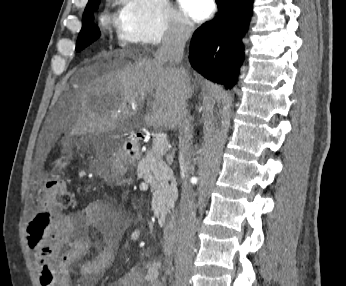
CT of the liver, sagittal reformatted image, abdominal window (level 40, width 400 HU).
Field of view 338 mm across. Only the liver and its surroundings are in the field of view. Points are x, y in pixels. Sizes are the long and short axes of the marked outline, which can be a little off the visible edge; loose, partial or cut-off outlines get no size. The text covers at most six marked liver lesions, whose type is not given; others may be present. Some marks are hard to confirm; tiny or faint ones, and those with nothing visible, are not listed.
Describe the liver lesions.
There is a rounded hypoattenuating mass lesion in the left hepatic lobe, measuring about 40 x 36 mm.
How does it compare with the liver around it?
It measures about 25 HU against about 50 HU in the liver around it.